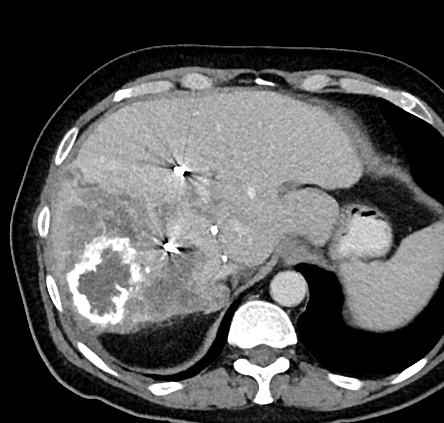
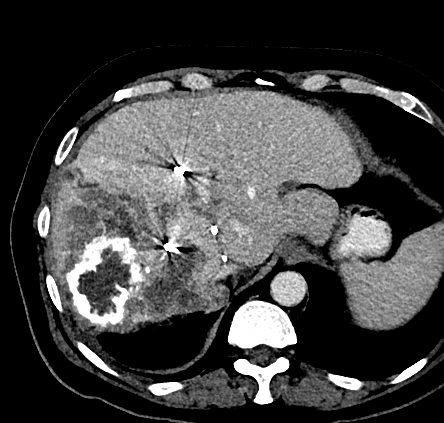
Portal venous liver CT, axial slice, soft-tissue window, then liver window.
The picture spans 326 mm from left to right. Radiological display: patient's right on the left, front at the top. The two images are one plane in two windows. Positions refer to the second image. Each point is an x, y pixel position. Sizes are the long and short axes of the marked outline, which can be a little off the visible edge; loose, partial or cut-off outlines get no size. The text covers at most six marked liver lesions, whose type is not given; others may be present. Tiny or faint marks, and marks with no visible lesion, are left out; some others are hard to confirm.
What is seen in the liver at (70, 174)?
Poorly enhancing, hypoattenuating lesion in the right liver lobe. It measures about 60 HU against about 115 HU in the liver around it.
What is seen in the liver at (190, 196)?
Hypoattenuating lesion in the liver. It is larger on the slices above. Its attenuation is about 75 HU; the adjacent liver is about 115 HU.
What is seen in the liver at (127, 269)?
Large heterogeneous lesion mostly in the right hepatic lobe. It contains markedly hyperattenuating material (over 300 HU).